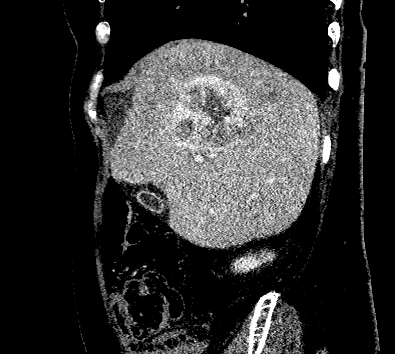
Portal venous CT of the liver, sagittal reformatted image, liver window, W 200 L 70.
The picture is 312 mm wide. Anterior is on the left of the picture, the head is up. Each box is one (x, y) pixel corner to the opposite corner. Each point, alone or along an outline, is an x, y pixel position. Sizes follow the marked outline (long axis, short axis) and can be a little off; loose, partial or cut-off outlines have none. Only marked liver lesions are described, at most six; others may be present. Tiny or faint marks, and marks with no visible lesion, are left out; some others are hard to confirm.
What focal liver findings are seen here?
There is a large heterogeneously enhancing lesion in the right liver lobe.
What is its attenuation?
It enhances only in part, measuring from about 30 to 140 HU. Its outline is notched, as when neighboring lesions touch.
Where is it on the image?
It lies at (210, 100).